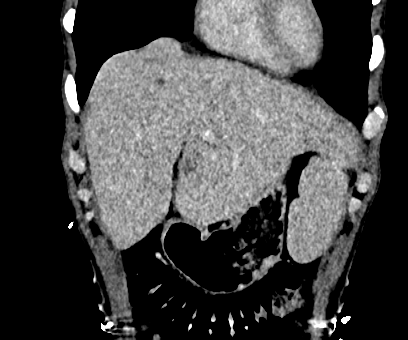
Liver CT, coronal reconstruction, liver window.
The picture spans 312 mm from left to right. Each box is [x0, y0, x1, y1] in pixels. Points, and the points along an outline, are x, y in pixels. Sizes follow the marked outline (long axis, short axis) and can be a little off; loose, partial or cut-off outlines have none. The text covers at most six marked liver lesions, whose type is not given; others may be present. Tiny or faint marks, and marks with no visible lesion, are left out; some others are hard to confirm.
{"findings": "This plane shows at least two marked liver lesions. (1) Hypoattenuating lesion in the liver, at (186, 168). (2) Hypoattenuating focal lesion, 7 mm, in the liver, outline 158,78 162,78 164,81 162,85 156,84 156,80. Lesion 2 is too small to characterize.", "appearance": "Lesion 1 is hypoattenuating to the liver parenchyma by about 25 HU (65 versus 90 HU).", "impression": "Multiple liver lesions."}